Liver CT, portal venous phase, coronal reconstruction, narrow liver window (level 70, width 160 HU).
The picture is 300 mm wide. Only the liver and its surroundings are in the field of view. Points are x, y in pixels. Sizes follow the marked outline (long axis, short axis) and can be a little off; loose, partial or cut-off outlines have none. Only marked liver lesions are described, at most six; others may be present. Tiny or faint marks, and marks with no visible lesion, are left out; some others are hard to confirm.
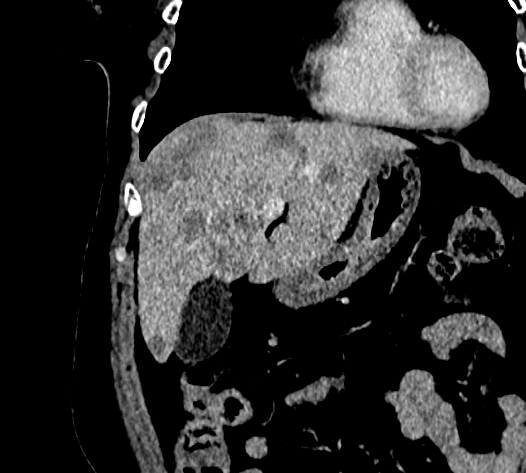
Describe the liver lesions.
There are eight marked areas on this plane; they are parts of seven liver lesions. (1a) Faintly hypoattenuating part, 5.2 x 2.1 cm overall, mostly in the right hepatic lobe, at (178, 166). (2) Ovoid hypoattenuating lesion, 2.6 x 1.8 cm, mostly in the left hepatic lobe, at (281, 137). (3) 1.5 x 1.2 cm hypoattenuating lesion in the right lobe, at (192, 224). (4) Hypoattenuating lesion, in the left lobe, at (372, 159). (5) Rounded faintly hypoattenuating lesion, 1.4 x 1.2 cm, in the liver, at (223, 256). (6) Round hypoattenuating focal lesion in the left hepatic lobe, at (332, 175). Only its margin lies in this plane.
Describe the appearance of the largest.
Part 1a measures about 60 HU against about 75 HU in the liver around it. It may consist of adjoining lesions.